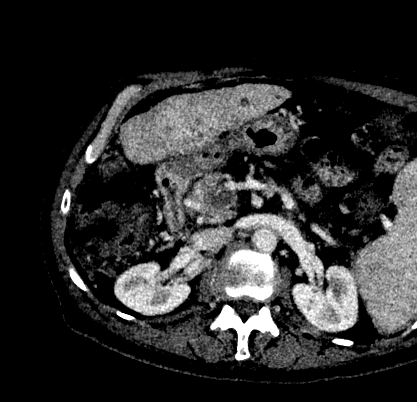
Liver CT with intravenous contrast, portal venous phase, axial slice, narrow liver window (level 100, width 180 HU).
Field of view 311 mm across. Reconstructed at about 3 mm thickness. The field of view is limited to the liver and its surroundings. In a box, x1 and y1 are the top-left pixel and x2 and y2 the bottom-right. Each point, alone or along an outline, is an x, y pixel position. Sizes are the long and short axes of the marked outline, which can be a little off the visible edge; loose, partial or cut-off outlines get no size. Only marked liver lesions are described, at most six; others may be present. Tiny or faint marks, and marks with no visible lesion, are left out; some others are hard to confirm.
- Findings: This slice shows a hypoattenuating lesion in the left lobe, about 7 mm. At this size it is too small to characterize.
- Position: It lies within x1=240 y1=98 x2=248 y2=105.
- Impression: Hypoattenuating lesion, 7 mm, in the left lobe.